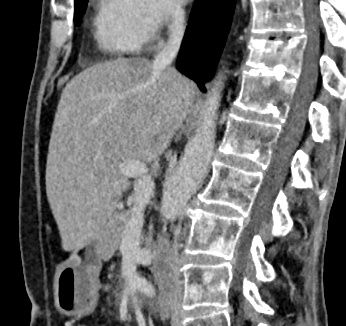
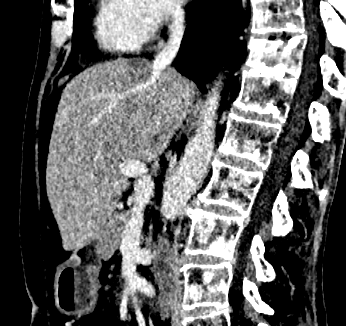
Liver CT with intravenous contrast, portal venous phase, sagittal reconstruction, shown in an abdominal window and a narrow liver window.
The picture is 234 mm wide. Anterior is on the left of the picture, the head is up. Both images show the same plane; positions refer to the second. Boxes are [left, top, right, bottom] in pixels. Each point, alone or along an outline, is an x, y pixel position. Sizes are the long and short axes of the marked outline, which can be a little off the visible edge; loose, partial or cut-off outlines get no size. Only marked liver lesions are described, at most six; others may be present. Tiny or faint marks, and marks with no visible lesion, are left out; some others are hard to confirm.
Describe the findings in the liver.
Hypoattenuating lesion in the left lobe.
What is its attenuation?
It measures about 70 HU against about 95 HU in the liver around it.
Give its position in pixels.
Position: (139, 68).